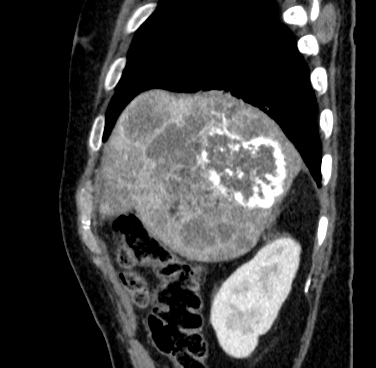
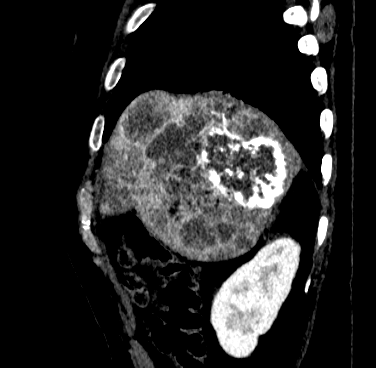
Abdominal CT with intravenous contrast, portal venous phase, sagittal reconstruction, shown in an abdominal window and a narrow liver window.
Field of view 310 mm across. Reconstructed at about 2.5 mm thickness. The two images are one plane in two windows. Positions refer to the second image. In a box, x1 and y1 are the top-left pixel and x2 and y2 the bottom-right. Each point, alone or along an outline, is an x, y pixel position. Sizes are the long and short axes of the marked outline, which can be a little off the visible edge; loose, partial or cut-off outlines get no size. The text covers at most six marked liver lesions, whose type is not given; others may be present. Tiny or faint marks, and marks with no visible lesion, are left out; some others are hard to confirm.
FINDINGS: There is a large heterogeneous lesion in the right liver lobe, abutting the liver capsule. Its outline is notched, as when neighboring lesions touch. It contains markedly hyperattenuating material (over 300 HU) at (257, 142). Position: (226, 164).
Summary: Large heterogeneous lesion in the right liver lobe.